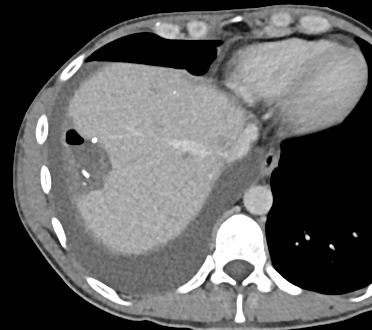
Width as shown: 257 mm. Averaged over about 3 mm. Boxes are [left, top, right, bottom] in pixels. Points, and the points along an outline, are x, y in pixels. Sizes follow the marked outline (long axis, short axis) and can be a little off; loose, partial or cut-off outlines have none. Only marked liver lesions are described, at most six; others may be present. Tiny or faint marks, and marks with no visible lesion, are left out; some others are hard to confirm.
Portal venous liver CT, axial slice, abdominal window (level 50, width 350 HU).
Hypoattenuating lesion in the liver, about 6 mm. At this size it is too small to characterize. Position: [219, 137, 225, 144].